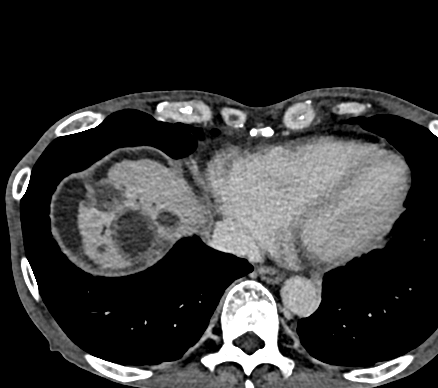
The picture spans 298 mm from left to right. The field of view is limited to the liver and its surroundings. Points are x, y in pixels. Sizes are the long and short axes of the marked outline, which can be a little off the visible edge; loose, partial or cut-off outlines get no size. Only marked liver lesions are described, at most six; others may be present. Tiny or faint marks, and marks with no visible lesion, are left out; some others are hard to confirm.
Abdominal CT, portal venous phase, transverse slice, liver window.
Findings: This slice shows two marked areas that join into one lesion outside it. (1a) Hypoattenuating part, 66 by 35 mm overall, mainly in the right lobe, at (133, 234). (1b) Hypoattenuating part, 7 mm, in the right hepatic lobe, at (102, 249). Part 1a measures about 35 HU against about 95 HU in the liver around it. It enhances only in part, measuring from about 15 to 70 HU. It may consist of adjoining lesions.